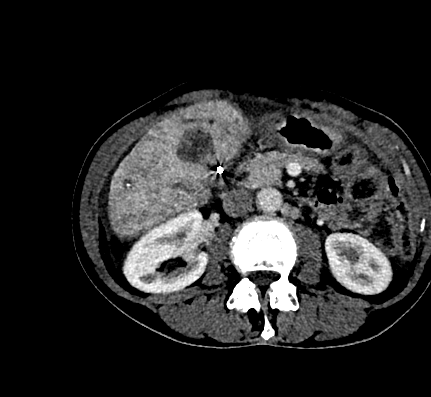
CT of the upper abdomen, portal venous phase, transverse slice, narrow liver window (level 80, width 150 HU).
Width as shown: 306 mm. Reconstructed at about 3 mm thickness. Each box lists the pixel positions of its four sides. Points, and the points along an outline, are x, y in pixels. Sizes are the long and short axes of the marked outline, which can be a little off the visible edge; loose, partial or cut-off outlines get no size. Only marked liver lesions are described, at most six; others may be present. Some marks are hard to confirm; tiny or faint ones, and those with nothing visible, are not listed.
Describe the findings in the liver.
A poorly enhancing, hypoattenuating focal lesion is seen in the liver. It is larger on the slices above.
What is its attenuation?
It measures about 45 HU against about 85 HU in the liver around it.
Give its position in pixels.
Location on the image: (196, 145).